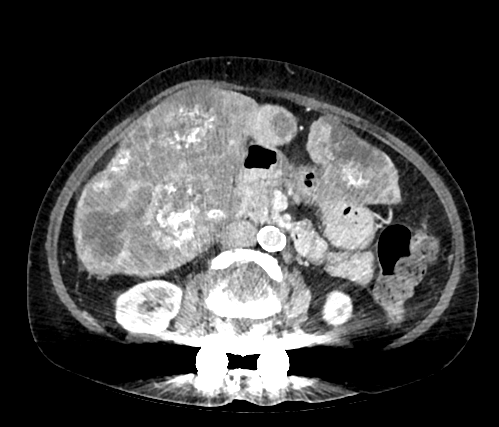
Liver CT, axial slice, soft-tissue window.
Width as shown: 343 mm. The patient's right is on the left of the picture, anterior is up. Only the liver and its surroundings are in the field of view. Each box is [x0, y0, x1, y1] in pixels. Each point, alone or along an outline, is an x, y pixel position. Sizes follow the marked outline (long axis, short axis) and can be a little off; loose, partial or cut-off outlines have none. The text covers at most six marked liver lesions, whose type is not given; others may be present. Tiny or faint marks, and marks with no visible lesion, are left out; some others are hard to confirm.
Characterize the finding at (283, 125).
Hypoattenuating lesion in the left hepatic lobe, subcapsular, about 19 by 17 mm. It is hypoattenuating to the liver parenchyma by about 70 HU (75 versus 145 HU).
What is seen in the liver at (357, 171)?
Hypoattenuating mass in the left hepatic lobe, about 66 by 47 mm. Its attenuation is about 85 HU; the adjacent liver is about 140 HU. It is heterogeneous, ranging from about 30 to 155 HU.
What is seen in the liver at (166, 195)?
Heterogeneous lesion in the liver, subcapsular, about 145 by 90 mm. It is heterogeneous, ranging from about 50 to 185 HU. A markedly hyperattenuating focus of over 300 HU lies within it at (176, 220).